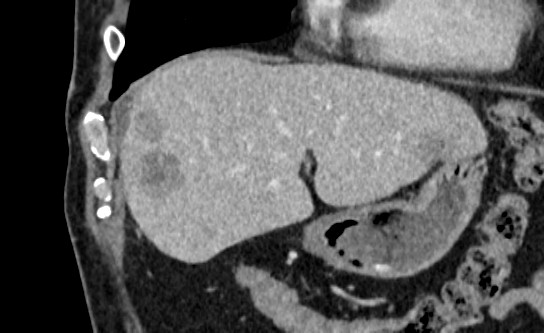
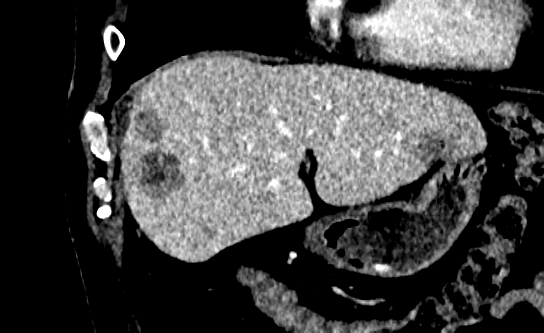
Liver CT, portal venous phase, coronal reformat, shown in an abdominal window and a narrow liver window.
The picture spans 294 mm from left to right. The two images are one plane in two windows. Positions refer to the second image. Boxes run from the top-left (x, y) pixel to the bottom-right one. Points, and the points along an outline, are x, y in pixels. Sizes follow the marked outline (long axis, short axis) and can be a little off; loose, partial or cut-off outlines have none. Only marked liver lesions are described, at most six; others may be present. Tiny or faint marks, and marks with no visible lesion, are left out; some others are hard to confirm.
This plane shows three marked areas, which belong to two liver lesions. (1a) Rounded hypoattenuating part mainly in the right lobe, at (157, 174). This plane passes near its edge. (2) 2.2 x 1.5 cm ovoid hypoattenuating lesion in the left hepatic lobe, within (416, 131) to (454, 162). (1b) Hypoattenuating part in the right liver lobe, at (146, 124). Only its margin lies in this plane. Part 1a's attenuation is about 60 HU; the adjacent liver is about 105 HU. It is partially enhancing, ranging from about 30 to 85 HU.